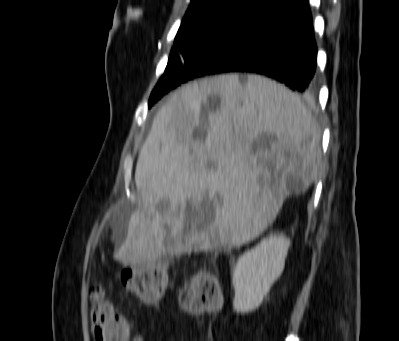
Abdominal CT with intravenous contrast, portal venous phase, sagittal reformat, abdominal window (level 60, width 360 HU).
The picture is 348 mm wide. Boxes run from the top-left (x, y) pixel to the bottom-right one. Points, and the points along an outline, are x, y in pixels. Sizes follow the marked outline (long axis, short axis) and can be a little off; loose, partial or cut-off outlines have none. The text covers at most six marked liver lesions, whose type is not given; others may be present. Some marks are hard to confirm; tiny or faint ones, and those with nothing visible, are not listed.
{"findings": "There are five marked areas on this plane; they are parts of two liver lesions. (1a) 73 by 52 mm hypoattenuating part in the right hepatic lobe, subcapsular, within (246, 132) to (310, 214). (1b) Large hypoattenuating part in the right hepatic lobe, at (195, 225). (1c) Large hypoattenuating part, in the right hepatic lobe, at (202, 146). (1d) Hypoattenuating part in the right liver lobe, posteriorly, at (308, 139). (2) Hypoattenuating lesion, 9 mm, in the right lobe, subcapsular, within (239, 74) to (247, 82). Lesion 2 is too small to characterize.", "appearance": "Part 1a's attenuation is about 40 HU; the adjacent liver is about 70 HU. It enhances only in part, measuring from about 10 to 65 HU.", "impression": "Multiple liver lesions in the right lobe. All are hypoattenuating to the liver."}